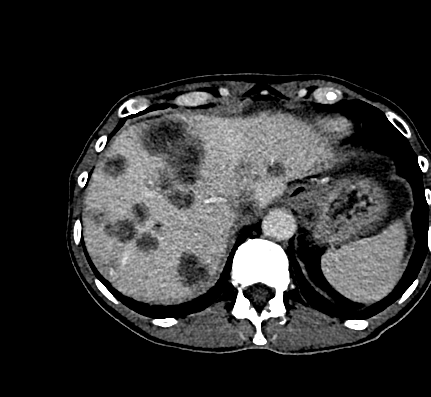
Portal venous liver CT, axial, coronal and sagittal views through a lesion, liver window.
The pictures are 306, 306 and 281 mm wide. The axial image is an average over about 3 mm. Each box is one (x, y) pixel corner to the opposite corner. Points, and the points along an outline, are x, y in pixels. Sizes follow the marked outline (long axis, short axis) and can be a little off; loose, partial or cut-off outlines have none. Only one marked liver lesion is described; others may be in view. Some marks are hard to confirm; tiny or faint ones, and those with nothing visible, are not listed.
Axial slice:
Hypoattenuating, poorly enhancing mass in the liver, about 68 by 36 mm. It is hypoattenuating to the liver parenchyma by about 50 HU (45 versus 95 HU). Its outline runs through 162,116 178,118 185,122 203,144 204,157 200,167 200,177 191,188 193,202 185,208 177,207 155,187 154,185 162,163 157,157 151,155 143,148 139,139 142,126 148,121.
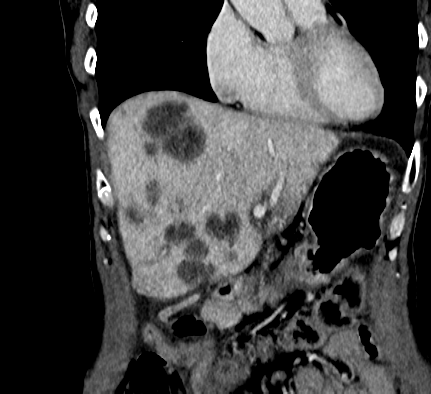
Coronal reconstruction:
49 by 46 mm. Its outline runs through 165,100 177,100 178,102 186,103 194,119 204,131 204,150 195,160 191,161 190,163 180,163 179,161 174,160 164,153 157,153 154,156 148,156 144,149 147,137 143,129 143,121 147,111 155,104 164,102.
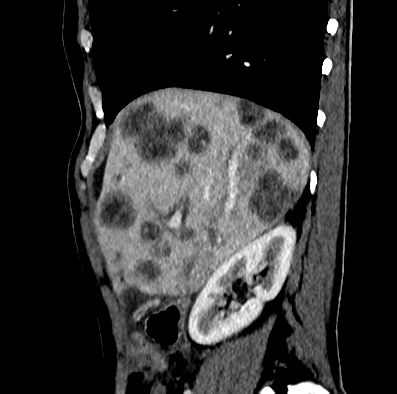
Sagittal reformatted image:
66 by 38 mm overall. Its edge follows 145,102 154,104 167,116 185,114 191,124 203,126 208,131 209,141 203,153 189,154 184,147 178,151 176,160 186,159 189,162 188,174 179,177 174,160 146,163 121,133 119,123 124,111 134,104.
IMPRESSION: The lesion spans 49 mm transverse, 67 mm anteroposterior and 60 mm craniocaudal, volume about 61 mL.